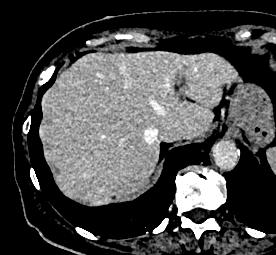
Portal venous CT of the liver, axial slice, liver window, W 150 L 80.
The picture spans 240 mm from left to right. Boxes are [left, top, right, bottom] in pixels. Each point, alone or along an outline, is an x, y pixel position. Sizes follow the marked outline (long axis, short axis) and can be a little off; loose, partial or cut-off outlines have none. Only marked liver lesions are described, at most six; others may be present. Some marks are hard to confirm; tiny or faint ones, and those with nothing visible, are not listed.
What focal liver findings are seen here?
This slice shows a hypoattenuating lesion in the right liver lobe, posteriorly, about 0.4 cm. It is too small to characterize.
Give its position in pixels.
Location on the image: [111, 196, 115, 199].